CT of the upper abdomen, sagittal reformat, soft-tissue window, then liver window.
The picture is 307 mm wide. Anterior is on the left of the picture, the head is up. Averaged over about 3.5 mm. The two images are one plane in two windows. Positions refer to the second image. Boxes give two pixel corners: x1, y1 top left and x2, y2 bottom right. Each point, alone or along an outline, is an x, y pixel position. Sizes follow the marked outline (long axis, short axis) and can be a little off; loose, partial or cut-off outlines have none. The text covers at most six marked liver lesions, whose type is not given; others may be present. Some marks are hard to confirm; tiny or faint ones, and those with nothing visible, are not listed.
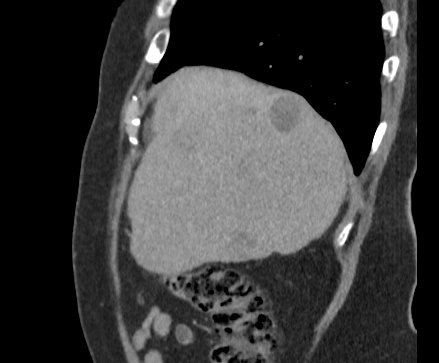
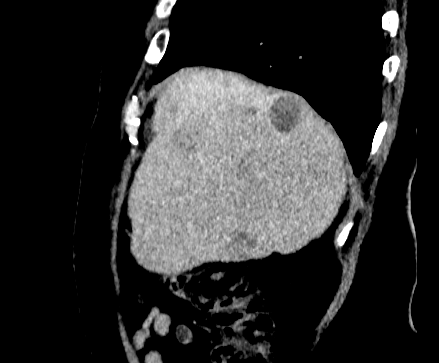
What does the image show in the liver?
Four marked liver lesions are seen on this plane. (1) Ovoid hypoattenuating lesion, 29 x 21 mm, in the right lobe, toward the back, abutting the liver capsule, outline 286,93 292,93 299,97 301,100 301,111 296,125 290,131 281,132 278,131 272,123 271,107 277,97. (2) Faintly hypoattenuating lesion, in the right hepatic lobe, at (242, 242). (3) 20 x 17 mm slightly hypoattenuating lesion in the right liver lobe, outline 176,130 197,132 197,135 195,135 193,139 194,148 191,151 184,151 183,149 174,148 172,146 171,139. (4) 7 x 5 mm hypoattenuating lesion in the right lobe, outline 250,107 254,109 254,113 248,115 245,112. At this size, lesion 4 is too small to characterize.
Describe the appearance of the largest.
Lesion 1 measures about 50 HU against about 85 HU in the liver around it.